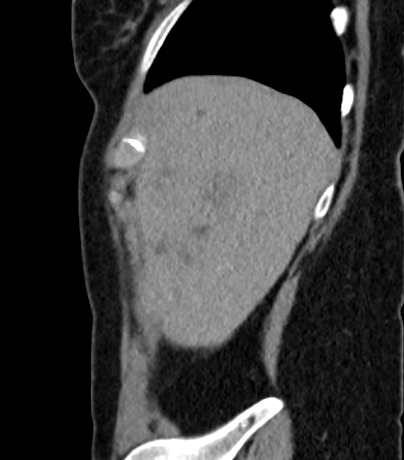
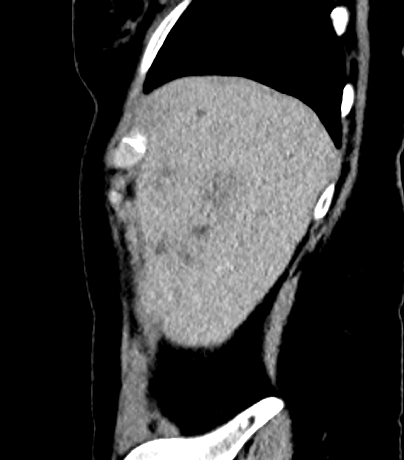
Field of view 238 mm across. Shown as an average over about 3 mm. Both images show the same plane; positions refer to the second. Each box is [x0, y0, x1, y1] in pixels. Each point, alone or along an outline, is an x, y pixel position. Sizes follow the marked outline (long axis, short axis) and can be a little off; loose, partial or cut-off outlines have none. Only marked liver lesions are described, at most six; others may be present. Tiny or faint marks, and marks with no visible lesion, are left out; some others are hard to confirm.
CT abdomen, sagittal reformat, soft-tissue window, then liver window.
Findings: This plane shows five marked areas, which belong to four liver lesions. (1) Hypoattenuating lesion, in the right liver lobe, at (215, 192). (2a) Hypoattenuating part in the right liver lobe, at (183, 251). Only its margin lies in this plane. (2b) Ovoid hypoattenuating part, in the right hepatic lobe, at (199, 231). Only its margin lies in this plane. (3) Hypoattenuating lesion, 0.6 cm, in the right lobe, outline 164,168 167,168 169,172 167,176 162,176 161,174. (4) Hypoattenuating lesion, 0.5 cm, in the right liver lobe, outline 198,110 203,110 203,115 197,115. Lesions 3 and 4 are too small to characterize. Lesion 1 is hypoattenuating to the liver parenchyma by about 20 HU (60 versus 80 HU).
IMPRESSION: Multiple liver lesions in the right lobe. All are hypoattenuating to the liver.